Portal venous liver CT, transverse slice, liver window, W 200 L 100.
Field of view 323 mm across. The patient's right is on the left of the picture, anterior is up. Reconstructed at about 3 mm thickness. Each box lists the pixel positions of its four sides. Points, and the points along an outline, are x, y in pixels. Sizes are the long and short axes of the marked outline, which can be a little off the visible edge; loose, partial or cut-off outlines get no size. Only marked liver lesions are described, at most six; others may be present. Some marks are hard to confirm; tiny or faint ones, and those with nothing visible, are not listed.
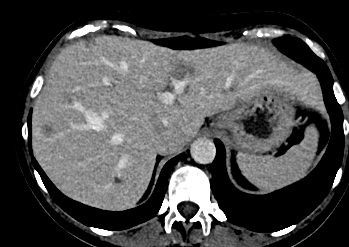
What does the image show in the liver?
At least six marked liver lesions are seen on this slice. (1) 19 by 16 mm hypoattenuating lesion in the left liver lobe, within left=173, top=61, right=193, bottom=77. (2) 11 by 10 mm hypoattenuating lesion in the right hepatic lobe, within left=41, top=125, right=52, bottom=135. (3) Mildly hypoattenuating lesion in the liver, at (158, 127). This slice passes near its lower end. (4) 8 by 6 mm hypoattenuating lesion in the right hepatic lobe, toward the back, within left=114, top=177, right=121, bottom=183. (5) 7 by 5 mm hypoattenuating focal lesion in the liver, within left=86, top=39, right=93, bottom=45. (6) Hypoattenuating focal lesion in the left liver lobe, at (224, 91). At this size, lesions 4 and 5 are too small to characterize.
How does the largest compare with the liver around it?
Lesion 1 is hypoattenuating to the liver parenchyma by about 30 HU (85 versus 115 HU).